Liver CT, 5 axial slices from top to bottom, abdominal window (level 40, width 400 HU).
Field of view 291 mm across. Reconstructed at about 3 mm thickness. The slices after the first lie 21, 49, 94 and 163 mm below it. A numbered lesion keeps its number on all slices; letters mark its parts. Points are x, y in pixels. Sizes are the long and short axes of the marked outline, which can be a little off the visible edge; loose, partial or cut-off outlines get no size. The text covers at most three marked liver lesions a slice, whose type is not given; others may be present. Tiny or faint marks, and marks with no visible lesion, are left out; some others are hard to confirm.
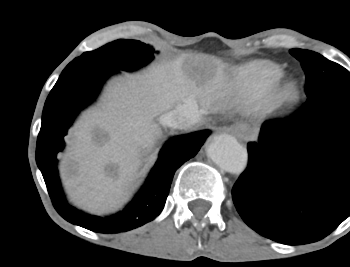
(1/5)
This slice shows four marked liver lesions. (1) 3.1 x 2.8 cm round hypoattenuating mass lesion in the left liver lobe, at (201, 70). (2) 1.8 x 1.5 cm hypoattenuating lesion in the right lobe, at (100, 136). (3) Round hypoattenuating lesion, 1.5 x 1.3 cm, in the right hepatic lobe, at (111, 170). Lesion 1 measures about 60 HU against about 95 HU in the liver around it.
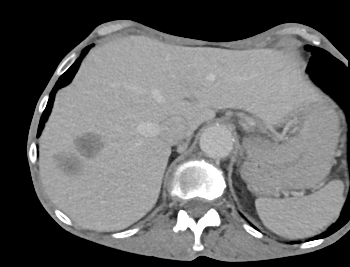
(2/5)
(4) A hypoattenuating lesion is seen in the right liver lobe; it measures about 4.4 x 2.3 cm overall on this slice. It measures about 50 HU against about 95 HU in the liver around it. It could be a cluster of lesions or two adjacent lesions that have merged.
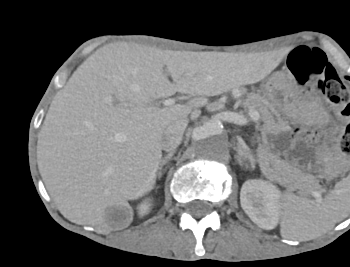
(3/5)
(5) This slice shows a round hypoattenuating lesion in the right hepatic lobe, posteriorly, about 2.2 x 2.1 cm. It is hypoattenuating to the liver parenchyma by about 45 HU (45 versus 90 HU).
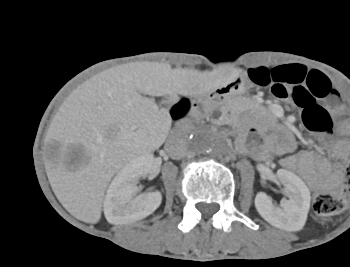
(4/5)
Two focal liver lesions are marked on this slice. (6) 4.2 x 2.5 cm ovoid hypoattenuating lesion in the right hepatic lobe, at (73, 157). (7) Oval hypoattenuating lesion in the right lobe, at (111, 131). This slice passes near its lower end. Lesion 6's attenuation is about 60 HU; the adjacent liver is about 95 HU.
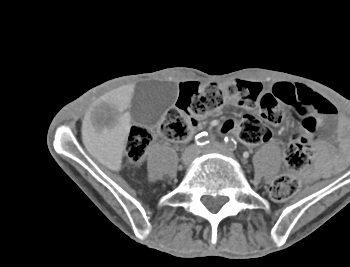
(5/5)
(8) Rounded hypoattenuating lesion in the right lobe, about 2.8 x 2.5 cm. It is hypoattenuating to the liver parenchyma by about 60 HU (45 versus 105 HU).
IMPRESSION: More than 15 liver lesions are marked in the scan in both lobes. The largest has a longest axial diameter of 46 mm over all slices, spans 32 mm from top to bottom and holds about 19 mL.